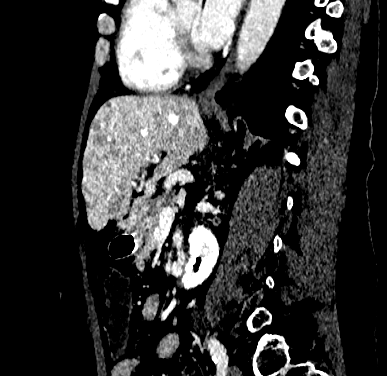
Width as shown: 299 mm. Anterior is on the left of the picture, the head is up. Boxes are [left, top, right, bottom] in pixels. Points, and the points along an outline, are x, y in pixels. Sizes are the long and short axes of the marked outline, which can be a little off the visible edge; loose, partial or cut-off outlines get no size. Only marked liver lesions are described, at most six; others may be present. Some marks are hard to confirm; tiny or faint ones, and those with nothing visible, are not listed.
CT of the upper abdomen with intravenous contrast, portal venous phase, sagittal reformatted image, liver window.
{"findings": "Two marked liver lesions are seen on this plane. (1) Mildly hypoattenuating lesion, in the left lobe, subcapsular, at (100, 138). (2) Ovoid hypoattenuating lesion, 1.5 x 1.0 cm, in the left lobe, outline 116,198 121,199 120,210 115,214 110,214 108,208 109,204 112,200.", "appearance": "Lesion 1 is hypoattenuating to the liver parenchyma by about 15 HU (120 versus 135 HU). Its outline is notched, as when neighboring lesions touch.", "impression": "Two liver lesions in the left lobe on this plane."}